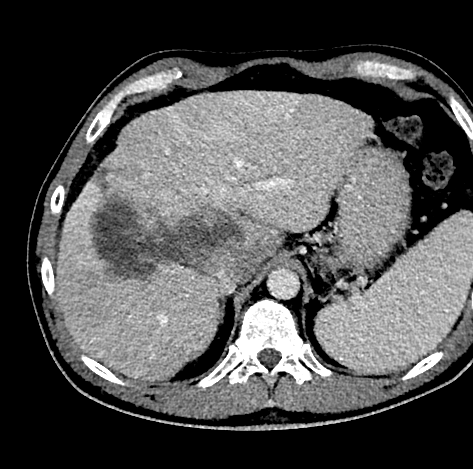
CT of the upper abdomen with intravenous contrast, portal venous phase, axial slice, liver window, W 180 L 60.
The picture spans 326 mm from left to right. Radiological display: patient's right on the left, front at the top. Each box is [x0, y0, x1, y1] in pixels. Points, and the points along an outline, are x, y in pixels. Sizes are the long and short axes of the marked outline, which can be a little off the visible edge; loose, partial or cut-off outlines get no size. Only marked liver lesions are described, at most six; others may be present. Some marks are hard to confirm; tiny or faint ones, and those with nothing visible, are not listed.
This slice shows a large hypoattenuating, poorly enhancing mass mainly in the right lobe. It is hypoattenuating to the liver parenchyma by about 45 HU (40 versus 85 HU). It may consist of adjoining lesions. Location on the image: (205, 239).